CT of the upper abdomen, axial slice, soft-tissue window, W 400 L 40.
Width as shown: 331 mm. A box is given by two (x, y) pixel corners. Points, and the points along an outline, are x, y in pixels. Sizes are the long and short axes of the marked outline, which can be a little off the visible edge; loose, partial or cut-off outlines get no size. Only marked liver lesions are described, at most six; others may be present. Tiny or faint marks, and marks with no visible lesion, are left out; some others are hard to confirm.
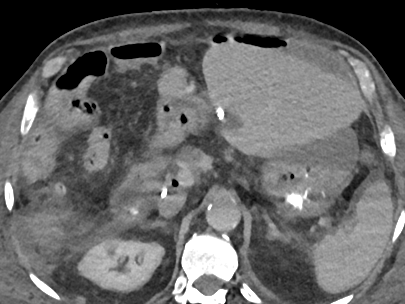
On this image: This slice shows an ovoid lesion in the liver, about 21 x 16 mm. It lies within (218, 113)-(242, 132).
Conclusion: Ovoid lesion in the liver, up to 2.1 cm here.